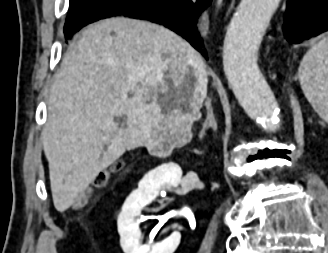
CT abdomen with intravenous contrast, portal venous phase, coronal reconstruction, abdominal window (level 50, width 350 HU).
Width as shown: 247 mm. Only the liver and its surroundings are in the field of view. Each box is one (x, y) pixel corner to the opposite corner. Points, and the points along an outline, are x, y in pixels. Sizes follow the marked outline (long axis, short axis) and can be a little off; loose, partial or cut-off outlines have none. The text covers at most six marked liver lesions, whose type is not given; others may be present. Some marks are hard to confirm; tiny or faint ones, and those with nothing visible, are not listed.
Findings: A large hypoattenuating lesion is seen in the right liver lobe. It is hypoattenuating to the liver parenchyma by about 45 HU (65 versus 110 HU). It enhances only in part, measuring from about 20 to 105 HU. It could be a cluster of lesions or two adjacent lesions that have merged. Location on the image: (174, 96).
Conclusion: Large hypoattenuating lesion in the right liver lobe.